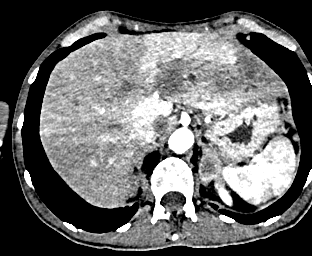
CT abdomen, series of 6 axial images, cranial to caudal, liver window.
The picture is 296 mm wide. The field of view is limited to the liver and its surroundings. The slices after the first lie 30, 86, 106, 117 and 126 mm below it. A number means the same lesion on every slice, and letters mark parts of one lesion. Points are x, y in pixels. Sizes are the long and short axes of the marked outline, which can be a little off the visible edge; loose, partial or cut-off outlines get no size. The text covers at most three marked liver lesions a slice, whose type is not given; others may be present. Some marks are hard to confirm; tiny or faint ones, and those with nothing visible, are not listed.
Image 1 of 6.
Two marked liver lesions are seen on this slice. (1) Large hypoattenuating lesion, in the left lobe, at (248, 73). (2) 1.9 x 1.6 cm hypoattenuating lesion in the liver, at (160, 124). Lesion 1's attenuation is about 65 HU; the adjacent liver is about 100 HU. It could be a cluster of lesions or two adjacent lesions that have merged.
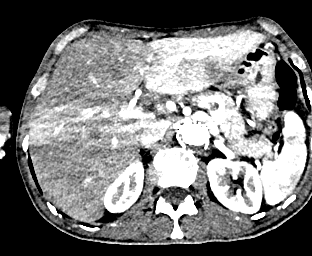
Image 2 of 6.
(1) Hypoattenuating lesion in the left lobe. It is larger on the slices above. Its attenuation is about 70 HU; the adjacent liver is about 100 HU. It lies at (212, 69).
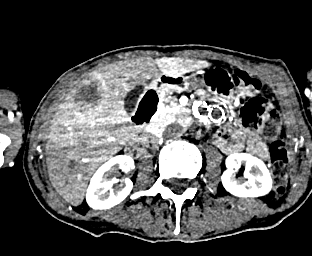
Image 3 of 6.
(3) This slice shows a hypoattenuating mass lesion in the right lobe. It measures about 55 HU against about 95 HU in the liver around it. Position: (87, 95).
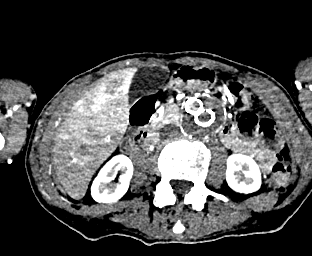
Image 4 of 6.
(4) This slice shows an ovoid lesion in the liver. It is larger on the slices below. Position: (115, 84).
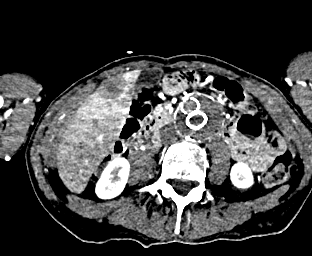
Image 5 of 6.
(4) Hypoattenuating lesion mostly in the right hepatic lobe, about 2.6 x 2.1 cm. It is hypoattenuating to the liver parenchyma by about 25 HU (65 versus 90 HU).
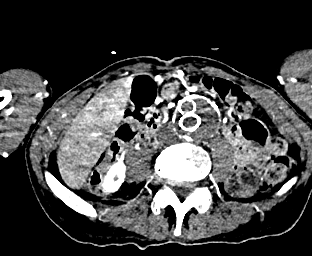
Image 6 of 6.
(4) There is a lesion in the right hepatic lobe. This slice passes near its lower end. Position: (112, 88).
Conclusion: Four marked liver lesions are seen on these slices in both lobes.